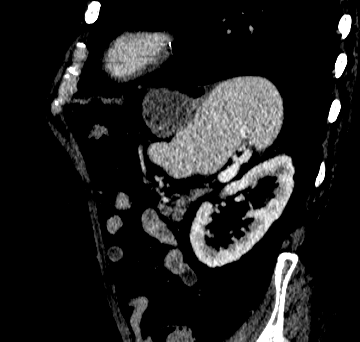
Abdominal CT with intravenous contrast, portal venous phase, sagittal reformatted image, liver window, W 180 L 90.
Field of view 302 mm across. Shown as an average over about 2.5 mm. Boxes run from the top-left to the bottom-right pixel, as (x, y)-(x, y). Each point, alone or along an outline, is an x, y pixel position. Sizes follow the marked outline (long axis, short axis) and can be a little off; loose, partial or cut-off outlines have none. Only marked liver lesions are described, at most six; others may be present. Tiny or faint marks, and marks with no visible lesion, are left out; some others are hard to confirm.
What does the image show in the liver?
A lesion is seen in the left lobe; it measures about 44 by 41 mm on this plane.
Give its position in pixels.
Position: (141, 88)-(193, 136).